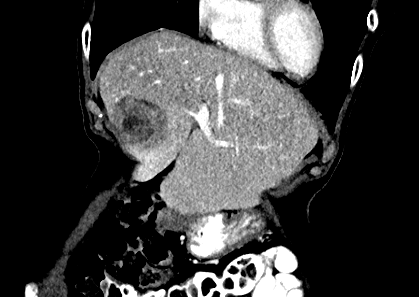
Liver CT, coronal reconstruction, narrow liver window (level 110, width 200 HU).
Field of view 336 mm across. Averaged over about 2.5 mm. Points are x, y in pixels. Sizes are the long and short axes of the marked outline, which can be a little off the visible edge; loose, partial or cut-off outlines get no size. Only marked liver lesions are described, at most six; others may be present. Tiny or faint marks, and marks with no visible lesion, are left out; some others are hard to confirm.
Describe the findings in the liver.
There is a hypoattenuating mass in the liver, measuring about 49 x 40 mm.
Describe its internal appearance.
It is hypoattenuating to the liver parenchyma by about 50 HU (85 versus 135 HU). Its attenuation is heterogeneous, from about 45 to 115 HU.